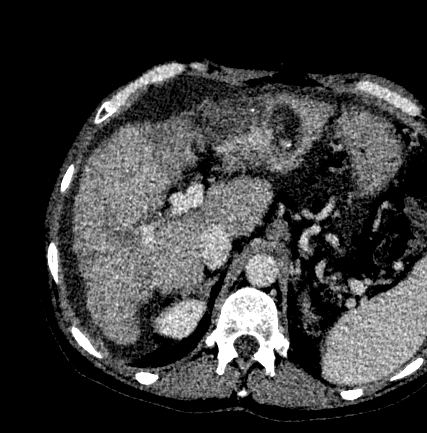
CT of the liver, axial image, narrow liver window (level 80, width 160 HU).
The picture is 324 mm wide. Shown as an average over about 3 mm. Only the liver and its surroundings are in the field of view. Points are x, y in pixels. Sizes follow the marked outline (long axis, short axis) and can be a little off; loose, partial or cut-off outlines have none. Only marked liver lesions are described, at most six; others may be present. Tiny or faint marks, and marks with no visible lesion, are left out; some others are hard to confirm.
FINDINGS: This slice shows two marked liver lesions. (1) 35 x 24 mm oval hypoattenuating lesion in the left hepatic lobe, at (285, 124). (2) Hypoattenuating mass in the left lobe, at (224, 126). Lesion 1 is hypoattenuating to the liver parenchyma by about 45 HU (30 versus 75 HU). Its attenuation is heterogeneous, from about 10 to 80 HU.
IMPRESSION: Two liver lesions in the left lobe on this slice.